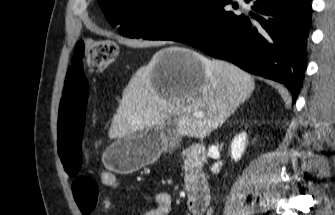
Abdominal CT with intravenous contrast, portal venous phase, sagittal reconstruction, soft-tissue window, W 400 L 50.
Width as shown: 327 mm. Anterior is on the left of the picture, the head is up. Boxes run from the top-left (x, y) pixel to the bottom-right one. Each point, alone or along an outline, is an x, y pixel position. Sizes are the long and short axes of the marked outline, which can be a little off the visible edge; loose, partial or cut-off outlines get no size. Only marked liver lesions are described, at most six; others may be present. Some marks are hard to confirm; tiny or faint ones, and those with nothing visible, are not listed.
Description: A rounded hypoattenuating mass is seen in the liver; it measures about 59 by 54 mm on this plane. It measures about 30 HU against about 100 HU in the liver around it. Its outline runs through 167,50 189,51 195,54 203,63 204,76 206,83 202,89 201,97 194,100 190,104 182,105 177,102 172,102 167,100 161,97 152,85 150,78 155,62 159,54.
Impression: Rounded hypoattenuating mass, 5.9 cm, in the liver.